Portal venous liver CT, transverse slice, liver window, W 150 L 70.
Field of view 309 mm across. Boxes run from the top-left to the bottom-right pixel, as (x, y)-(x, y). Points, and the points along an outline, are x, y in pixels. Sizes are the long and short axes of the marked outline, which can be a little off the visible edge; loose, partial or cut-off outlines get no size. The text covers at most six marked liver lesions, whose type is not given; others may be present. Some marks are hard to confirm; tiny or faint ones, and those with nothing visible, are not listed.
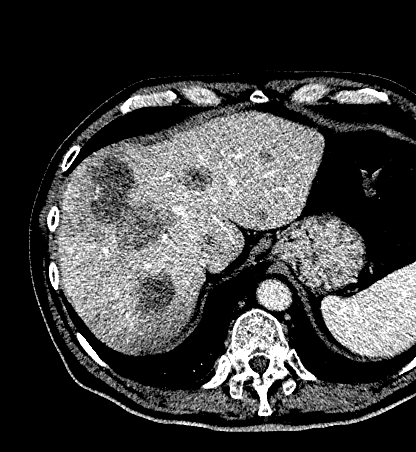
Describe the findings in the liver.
There are at least six marked areas on this slice; they are parts of at least five liver lesions. (1a) Lobulated poorly enhancing, hypoattenuating part, 79 x 45 mm overall, mostly in the right hepatic lobe, outline (101, 154) (113, 154) (118, 156) (130, 166) (134, 178) (134, 186) (130, 196) (134, 203) (152, 201) (174, 216) (174, 222) (156, 243) (137, 250) (123, 248) (119, 244) (116, 225) (99, 223) (91, 214) (89, 204) (93, 193) (85, 177) (85, 170) (86, 166). (1b) 34 x 28 mm poorly enhancing, hypoattenuating part in the right liver lobe, toward the back, outline (159, 274) (166, 274) (171, 277) (175, 288) (175, 296) (171, 303) (163, 311) (143, 311) (138, 307) (136, 294) (137, 289) (142, 280) (149, 276). (2) Hypoattenuating, poorly enhancing lesion, 22 x 18 mm, in the liver, outline (200, 167) (209, 172) (211, 177) (210, 184) (201, 190) (187, 188) (183, 183) (183, 176) (185, 171) (190, 168). (3) 10 x 9 mm hypoattenuating lesion in the left liver lobe, outline (258, 211) (263, 211) (266, 214) (265, 219) (261, 223) (258, 223) (255, 219) (255, 214). (4) Poorly enhancing, hypoattenuating lesion, 10 x 8 mm, in the liver, outline (206, 235) (212, 235) (214, 237) (215, 244) (213, 246) (205, 243) (204, 239). (5) Hypoattenuating focal lesion, 9 x 6 mm, in the left liver lobe, within (261, 152)-(271, 160). At this size, lesion 5 is too small to characterize.
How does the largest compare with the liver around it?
Part 1a measures about 55 HU against about 90 HU in the liver around it. Its outline is notched, as when neighboring lesions touch.